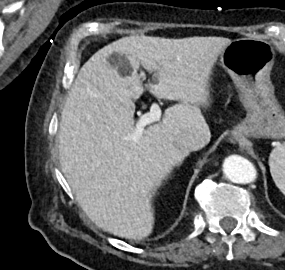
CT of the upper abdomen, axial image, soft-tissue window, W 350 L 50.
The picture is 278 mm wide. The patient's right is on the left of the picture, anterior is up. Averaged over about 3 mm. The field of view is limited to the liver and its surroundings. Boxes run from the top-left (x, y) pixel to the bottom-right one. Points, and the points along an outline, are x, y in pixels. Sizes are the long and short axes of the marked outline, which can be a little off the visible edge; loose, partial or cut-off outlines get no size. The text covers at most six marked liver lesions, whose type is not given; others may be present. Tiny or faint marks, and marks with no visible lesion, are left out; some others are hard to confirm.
Ovoid hypoattenuating lesion mainly in the right lobe, about 28 x 19 mm. Its attenuation is about 20 HU; the adjacent liver is about 110 HU. Its margin is well defined. Outline: 112,53 118,53 127,56 132,67 132,71 129,75 122,76 114,68 110,66 107,61 107,58.